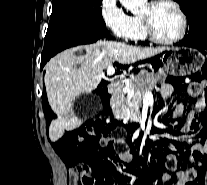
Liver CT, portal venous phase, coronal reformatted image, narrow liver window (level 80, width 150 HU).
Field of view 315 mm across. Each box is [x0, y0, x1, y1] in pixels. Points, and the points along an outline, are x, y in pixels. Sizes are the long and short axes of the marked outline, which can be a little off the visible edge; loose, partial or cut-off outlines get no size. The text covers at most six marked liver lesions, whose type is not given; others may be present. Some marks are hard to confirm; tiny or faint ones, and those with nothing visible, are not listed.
FINDINGS: This plane shows at least two marked liver lesions. (1) 21 by 15 mm oval hypoattenuating focal lesion in the right liver lobe, within [73, 46, 86, 55]. (2) Hypoattenuating lesion in the right lobe, at (77, 66). Lesion 1 is hypoattenuating to the liver parenchyma by about 45 HU (60 versus 105 HU).
Summary: Multiple liver lesions in the right lobe.